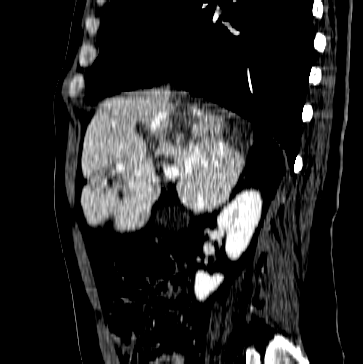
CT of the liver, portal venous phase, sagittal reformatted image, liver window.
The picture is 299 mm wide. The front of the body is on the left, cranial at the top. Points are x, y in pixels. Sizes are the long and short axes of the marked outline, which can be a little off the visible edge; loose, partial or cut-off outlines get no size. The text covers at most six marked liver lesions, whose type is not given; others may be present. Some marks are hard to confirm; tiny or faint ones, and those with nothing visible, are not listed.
{"findings": "One marked liver lesion appears as at least three separate parts on this plane. (1a) Hypoattenuating, poorly enhancing part, 4.4 x 2.6 cm, in the liver, at (180, 132). (1b) Poorly enhancing, hypoattenuating part, 3.0 x 2.3 cm, in the right hepatic lobe, subcapsular, at (236, 133). (1c) Lobulated hypoattenuating, poorly enhancing part in the liver, 2.9 x 1.2 cm overall, at (143, 129).", "appearance": "Part 1a measures about 55 HU against about 110 HU in the liver around it."}